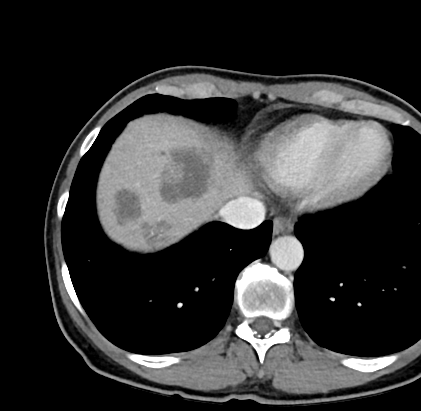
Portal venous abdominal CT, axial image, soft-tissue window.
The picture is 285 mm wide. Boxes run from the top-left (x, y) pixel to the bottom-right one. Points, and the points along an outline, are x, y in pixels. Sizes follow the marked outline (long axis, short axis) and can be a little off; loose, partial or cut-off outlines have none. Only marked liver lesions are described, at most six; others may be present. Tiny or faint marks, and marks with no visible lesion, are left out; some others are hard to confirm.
{"findings": "This slice shows three marked areas, which belong to two liver lesions. (1) 43 x 34 mm hypoattenuating mass in the liver, within (160, 148) to (211, 202). (2a) 24 x 18 mm poorly enhancing, hypoattenuating part in the right liver lobe, within (114, 189) to (141, 223). (2b) Hypoattenuating part in the right liver lobe, at (158, 232).", "appearance": "Lesion 1's attenuation is about 50 HU; the adjacent liver is about 110 HU. It enhances only in part, measuring from about 35 to 85 HU.", "impression": "Multiple liver lesions, up to 4.3 cm here. All are hypoattenuating to the liver."}